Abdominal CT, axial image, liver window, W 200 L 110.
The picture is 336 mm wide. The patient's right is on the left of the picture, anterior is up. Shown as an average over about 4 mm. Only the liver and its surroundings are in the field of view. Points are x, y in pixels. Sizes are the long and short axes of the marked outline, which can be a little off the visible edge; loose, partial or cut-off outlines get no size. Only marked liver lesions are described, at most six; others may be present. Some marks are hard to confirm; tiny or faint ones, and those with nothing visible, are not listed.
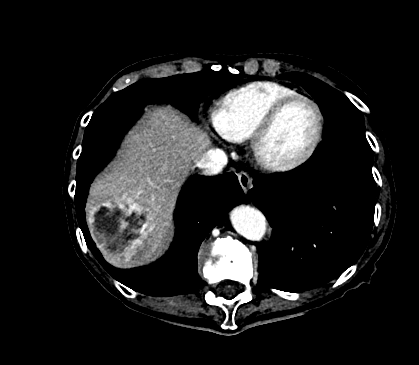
FINDINGS: A hypoattenuating lesion is seen in the right hepatic lobe, abutting the liver capsule. Its attenuation is about 65 HU; the adjacent liver is about 125 HU. Its attenuation is heterogeneous, from about 35 to 110 HU. It is well circumscribed. Location on the image: (115, 229).
Conclusion: Hypoattenuating lesion in the right hepatic lobe on this slice.